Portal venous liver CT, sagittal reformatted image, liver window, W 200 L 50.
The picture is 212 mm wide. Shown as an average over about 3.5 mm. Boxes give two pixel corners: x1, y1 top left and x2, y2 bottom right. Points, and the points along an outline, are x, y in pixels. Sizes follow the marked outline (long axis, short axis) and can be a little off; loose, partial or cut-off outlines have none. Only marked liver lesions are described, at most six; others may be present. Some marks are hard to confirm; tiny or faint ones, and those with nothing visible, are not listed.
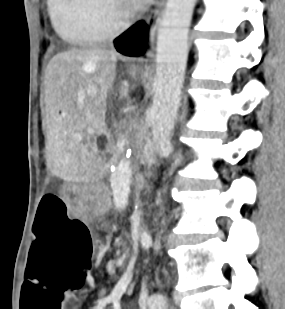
Ovoid hypoattenuating lesion in the left liver lobe, about 12 by 8 mm. Its attenuation is about 10 HU; the adjacent liver is about 75 HU. It is well circumscribed. Its bounding box is x1=97 y1=135 x2=107 y2=150.